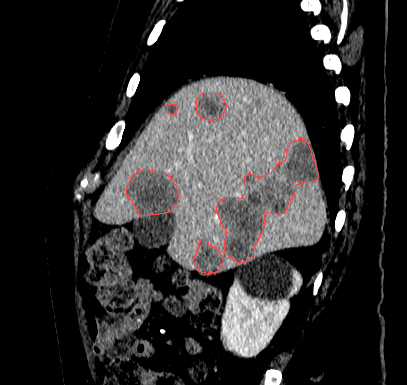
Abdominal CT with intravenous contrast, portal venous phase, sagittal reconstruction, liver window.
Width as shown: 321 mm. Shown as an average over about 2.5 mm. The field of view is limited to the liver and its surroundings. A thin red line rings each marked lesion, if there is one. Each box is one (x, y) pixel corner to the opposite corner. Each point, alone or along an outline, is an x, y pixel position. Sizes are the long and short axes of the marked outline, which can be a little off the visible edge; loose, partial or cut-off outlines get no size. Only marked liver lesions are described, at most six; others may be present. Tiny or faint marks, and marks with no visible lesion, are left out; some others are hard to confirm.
{"findings": "There are five marked areas on this plane; they are parts of four liver lesions. (1a) Hypoattenuating part in the right hepatic lobe, 109 by 40 mm overall, at (243, 218). (2) Poorly enhancing, hypoattenuating mass lesion, 41 by 36 mm, in the right liver lobe, toward the front, at (152, 192). (1b) Hypoattenuating, poorly enhancing part, 27 by 22 mm, in the right lobe, at (208, 259). (3) 23 by 21 mm round hypoattenuating lesion in the right hepatic lobe, at (210, 106). (4) Hypoattenuating lesion, 8 mm, in the right lobe, at (172, 109). At this size, lesion 4 is too small to characterize.", "appearance": "Part 1a is hypoattenuating to the liver parenchyma by about 35 HU (60 versus 95 HU). It may consist of adjoining lesions.", "impression": "Multiple liver lesions in the right lobe, up to 10.9 cm here. All are hypoattenuating to the liver."}